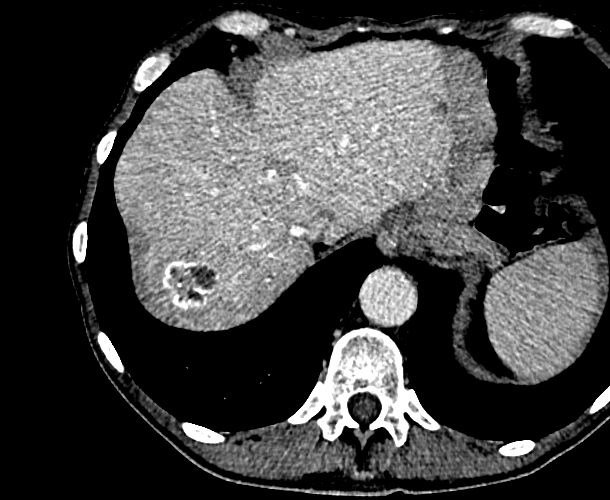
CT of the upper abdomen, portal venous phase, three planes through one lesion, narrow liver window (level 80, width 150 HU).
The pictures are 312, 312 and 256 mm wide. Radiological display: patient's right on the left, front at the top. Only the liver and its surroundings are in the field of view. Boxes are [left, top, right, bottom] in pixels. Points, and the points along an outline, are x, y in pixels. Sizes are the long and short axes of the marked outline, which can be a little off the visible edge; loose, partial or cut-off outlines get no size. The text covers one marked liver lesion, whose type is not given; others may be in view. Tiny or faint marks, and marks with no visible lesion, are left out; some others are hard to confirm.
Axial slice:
There is a heterogeneous focal lesion in the right lobe, measuring about 28 by 24 mm. Its outline runs through 179,264 205,267 213,274 214,282 206,297 194,307 173,307 165,299 163,293 164,277 172,266.
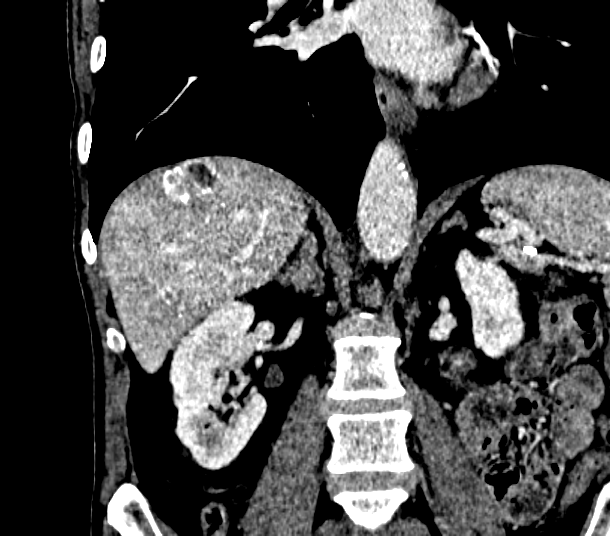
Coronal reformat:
26 by 22 mm. Its outline runs through 191,162 204,164 213,176 213,183 211,187 203,191 195,199 185,204 174,204 165,193 163,174 167,168 182,166.
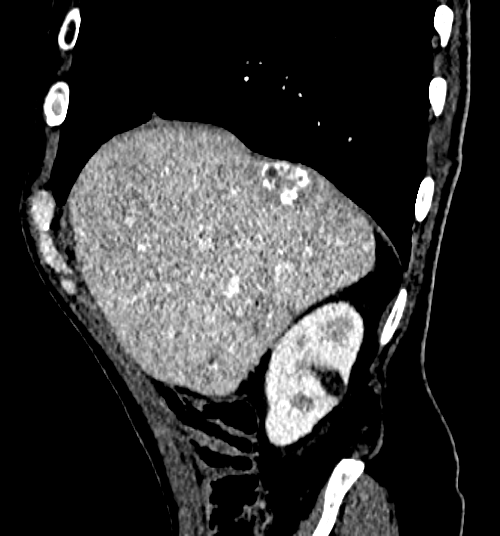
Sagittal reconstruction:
24 by 21 mm. Its outline runs through 279,164 296,166 308,178 308,187 303,197 295,204 277,202 271,199 264,189 264,174 267,168 278,166.
Impression: The lesion has a longest axial diameter of 28 mm over all slices, spans 22 mm from top to bottom and holds about 6.7 mL.